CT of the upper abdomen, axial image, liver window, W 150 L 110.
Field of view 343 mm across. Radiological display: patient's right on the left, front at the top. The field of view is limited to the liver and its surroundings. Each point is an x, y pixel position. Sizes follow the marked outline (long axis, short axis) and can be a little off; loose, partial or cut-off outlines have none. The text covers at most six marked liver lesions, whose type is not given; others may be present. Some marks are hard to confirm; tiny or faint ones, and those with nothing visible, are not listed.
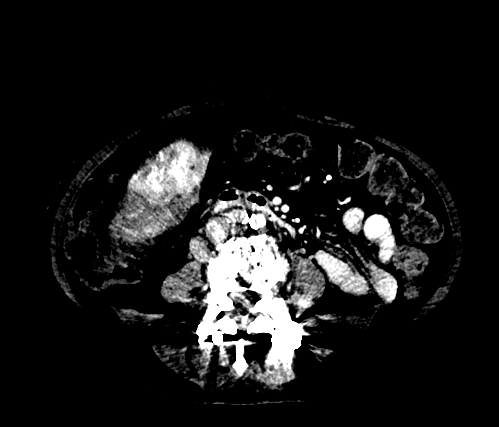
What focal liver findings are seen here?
A large mass is seen in the liver, subcapsular. It is larger on the slices above.
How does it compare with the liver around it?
It is heterogeneous.
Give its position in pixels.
Location on the image: (160, 194).